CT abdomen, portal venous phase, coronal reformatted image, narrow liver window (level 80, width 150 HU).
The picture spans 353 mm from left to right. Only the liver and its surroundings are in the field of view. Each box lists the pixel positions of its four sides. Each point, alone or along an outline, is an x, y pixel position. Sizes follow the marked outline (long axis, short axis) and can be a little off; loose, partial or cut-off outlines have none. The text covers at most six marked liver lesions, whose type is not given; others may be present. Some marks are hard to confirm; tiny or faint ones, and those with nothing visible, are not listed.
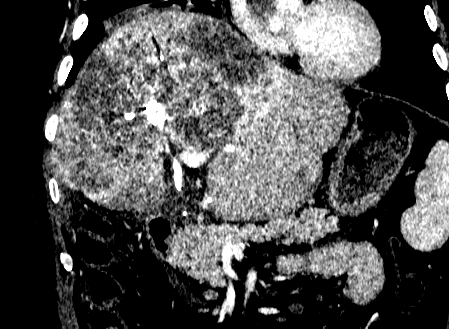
Description: Two marked liver lesions are seen on this plane. (1) Large lobulated hypoattenuating lesion mainly in the right lobe, at (110, 148). (2) Round poorly enhancing, hypoattenuating focal lesion in the left hepatic lobe, at (301, 174). This plane passes near its edge. Lesion 1 measures about 75 HU against about 100 HU in the liver around it. Its attenuation is heterogeneous, from about 35 to 125 HU. It may consist of adjoining lesions. It contains markedly hyperattenuating material (over 1000 HU) at (151, 109).
Impression: Multiple liver lesions in both lobes.